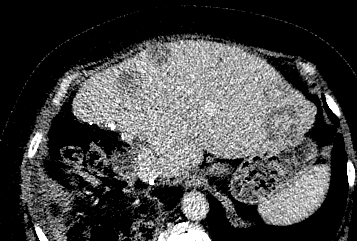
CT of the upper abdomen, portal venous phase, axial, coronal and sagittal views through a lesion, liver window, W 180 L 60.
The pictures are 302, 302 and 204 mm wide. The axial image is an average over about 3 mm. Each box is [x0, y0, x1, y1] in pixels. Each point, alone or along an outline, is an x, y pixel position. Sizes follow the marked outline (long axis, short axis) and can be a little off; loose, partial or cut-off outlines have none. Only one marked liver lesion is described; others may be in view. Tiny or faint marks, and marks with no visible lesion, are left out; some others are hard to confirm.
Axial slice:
This slice shows a rounded poorly enhancing, hypoattenuating lesion in the liver, about 2.0 x 1.9 cm. Its attenuation is about 55 HU; the adjacent liver is about 95 HU. Its bounding box is [148, 43, 170, 65].
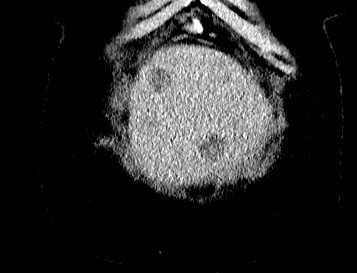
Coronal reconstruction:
2.0 x 1.9 cm. Its bounding box is [148, 69, 170, 91].
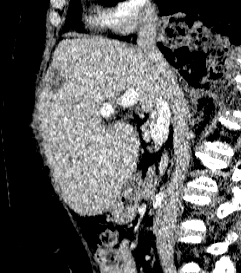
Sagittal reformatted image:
2.0 x 2.0 cm. Location on the image: [43, 69, 65, 91].
Summary: The lesion spans 19 mm transverse, 19 mm anteroposterior and 21 mm craniocaudal, volume about 3.7 mL.